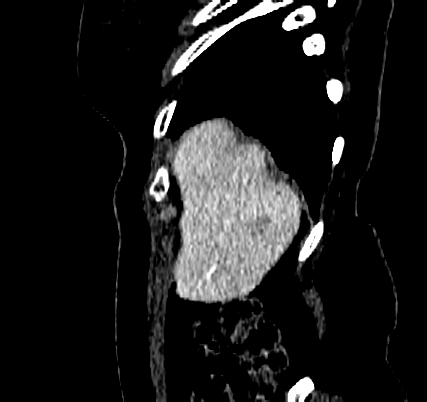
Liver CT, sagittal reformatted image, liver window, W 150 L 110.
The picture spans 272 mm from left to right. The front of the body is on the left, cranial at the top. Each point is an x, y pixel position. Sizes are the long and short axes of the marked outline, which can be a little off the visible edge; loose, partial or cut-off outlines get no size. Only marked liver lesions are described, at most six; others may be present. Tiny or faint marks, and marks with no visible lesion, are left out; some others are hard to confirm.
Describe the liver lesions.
A hypoattenuating lesion is seen in the right lobe.
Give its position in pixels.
Position: (259, 223).